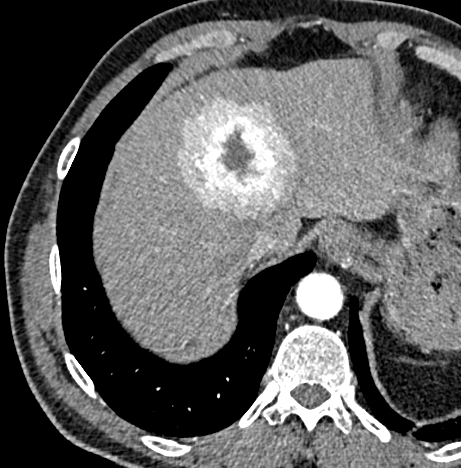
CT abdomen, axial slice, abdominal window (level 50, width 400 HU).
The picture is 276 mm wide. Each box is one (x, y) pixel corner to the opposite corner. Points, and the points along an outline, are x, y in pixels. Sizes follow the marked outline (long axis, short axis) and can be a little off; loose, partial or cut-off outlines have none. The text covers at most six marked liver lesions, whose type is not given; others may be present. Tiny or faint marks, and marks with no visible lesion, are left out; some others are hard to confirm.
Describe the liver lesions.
A rounded heterogeneous lesion is seen in the liver; it measures about 73 by 66 mm on this slice.
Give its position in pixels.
It lies within (180, 102) to (292, 216).